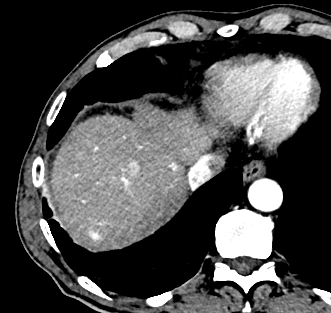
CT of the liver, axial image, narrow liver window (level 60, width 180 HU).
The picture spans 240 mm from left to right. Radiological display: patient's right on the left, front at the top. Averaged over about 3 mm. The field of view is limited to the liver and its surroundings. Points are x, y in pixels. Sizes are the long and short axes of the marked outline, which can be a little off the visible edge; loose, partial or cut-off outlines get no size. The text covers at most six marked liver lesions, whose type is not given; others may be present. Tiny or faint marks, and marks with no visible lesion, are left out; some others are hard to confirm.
{"findings": "Three focal liver lesions are marked on this slice. (1) Hyperattenuating lesion in the right liver lobe, at (130, 180). (2) 9 by 7 mm hyperattenuating focal lesion in the right hepatic lobe, at (174, 166). (3) 9 by 5 mm hyperattenuating lesion in the right lobe, toward the back, at (95, 235).", "impression": "Multiple liver lesions in the right lobe. All are hyperattenuating to the liver."}